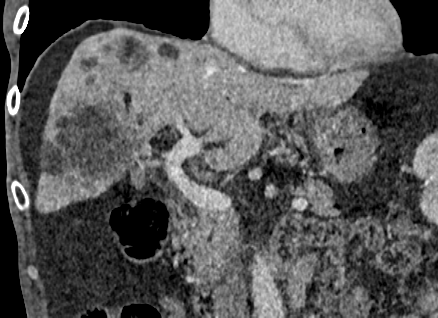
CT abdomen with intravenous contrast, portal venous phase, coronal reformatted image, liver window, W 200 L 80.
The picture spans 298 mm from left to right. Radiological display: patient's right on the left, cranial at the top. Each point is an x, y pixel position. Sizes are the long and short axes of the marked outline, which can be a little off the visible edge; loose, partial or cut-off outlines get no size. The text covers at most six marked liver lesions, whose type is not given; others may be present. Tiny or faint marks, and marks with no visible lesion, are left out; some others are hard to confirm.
Description: There are five marked areas on this plane; they are parts of two liver lesions. (1) Large hypoattenuating lesion, in the right liver lobe, at (93, 144). (2a) 32 by 20 mm hypoattenuating part in the right lobe, at (129, 51). (2b) 14 by 10 mm oval hypoattenuating, poorly enhancing part in the right lobe, at (89, 63). (2c) 15 by 9 mm hypoattenuating part in the liver, at (165, 49). (2d) Hypoattenuating part, 6 mm, in the right hepatic lobe, at (90, 80). Lesion 1 measures about 50 HU against about 90 HU in the liver around it. It is partially enhancing, ranging from about 30 to 85 HU.
Impression: Multiple liver lesions. All are hypoattenuating to the liver.